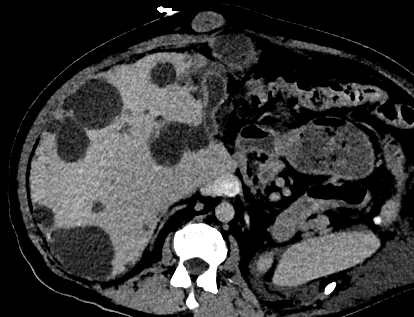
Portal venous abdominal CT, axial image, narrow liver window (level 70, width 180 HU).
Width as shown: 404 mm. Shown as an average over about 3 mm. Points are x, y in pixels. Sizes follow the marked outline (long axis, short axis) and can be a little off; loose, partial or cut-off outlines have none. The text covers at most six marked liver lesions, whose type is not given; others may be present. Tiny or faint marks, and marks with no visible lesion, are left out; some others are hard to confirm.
On this image: This slice shows eight marked areas, which belong to three liver lesions. (1a) Hypoattenuating part mostly in the right hepatic lobe, 89 by 53 mm overall, at (95, 104). (1b) Lobulated hypoattenuating part in the right hepatic lobe, subcapsular, 100 by 55 mm overall, at (87, 252). (1c) Large hypoattenuating part, in the left lobe, at (204, 79). (1d) Lobulated hypoattenuating part, 60 by 50 mm overall, mainly in the left lobe, at (168, 146). (1e) 38 by 28 mm oval hypoattenuating part in the left liver lobe, subcapsular, at (235, 49). (2) Rounded hypoattenuating lesion, 13 by 12 mm, in the right lobe, at (97, 207). Part 1a's attenuation is about 15 HU; the adjacent liver is about 80 HU. It may consist of adjoining lesions. It is well defined.
Conclusion: Multiple liver lesions in both lobes. All are hypoattenuating to the liver.